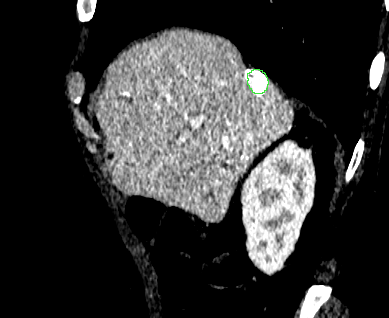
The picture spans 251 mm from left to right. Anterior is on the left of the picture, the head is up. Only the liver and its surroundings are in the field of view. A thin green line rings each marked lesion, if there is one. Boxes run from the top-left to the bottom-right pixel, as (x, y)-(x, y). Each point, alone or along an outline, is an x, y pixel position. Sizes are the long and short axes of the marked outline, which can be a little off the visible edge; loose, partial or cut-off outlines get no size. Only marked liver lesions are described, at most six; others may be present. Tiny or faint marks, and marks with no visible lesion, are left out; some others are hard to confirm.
CT of the liver with intravenous contrast, portal venous phase, sagittal reformatted image, narrow liver window (level 100, width 150 HU).
Findings: Markedly hyperattenuating focal lesion in the right liver lobe, subcapsular, about 15 x 12 mm. A markedly hyperattenuating focus of over 500 HU lies within it at (258, 87).
Summary: Markedly hyperattenuating focal lesion in the right liver lobe, up to 1.5 cm here.